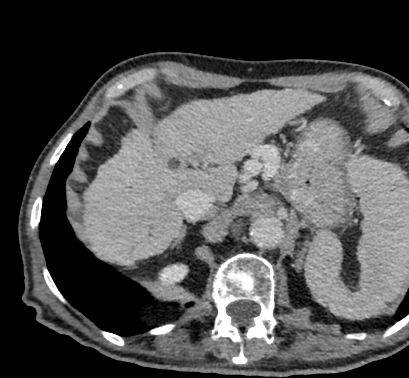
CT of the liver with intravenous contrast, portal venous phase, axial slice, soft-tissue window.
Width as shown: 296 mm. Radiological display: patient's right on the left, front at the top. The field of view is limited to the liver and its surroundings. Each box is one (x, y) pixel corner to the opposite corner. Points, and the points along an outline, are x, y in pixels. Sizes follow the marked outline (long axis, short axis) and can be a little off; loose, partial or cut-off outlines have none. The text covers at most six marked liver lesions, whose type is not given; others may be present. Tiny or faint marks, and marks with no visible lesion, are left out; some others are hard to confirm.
On this image: This slice shows a rounded hypoattenuating lesion in the liver. This slice passes near its upper end. It measures about 20 HU against about 95 HU in the liver around it. It is well defined. It lies at (174, 163).
Summary: Rounded hypoattenuating lesion in the liver.